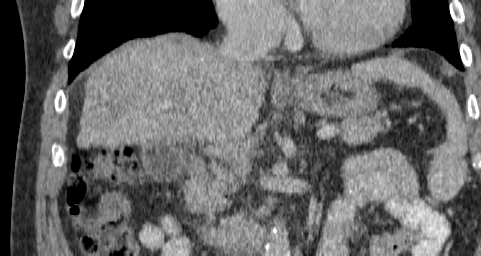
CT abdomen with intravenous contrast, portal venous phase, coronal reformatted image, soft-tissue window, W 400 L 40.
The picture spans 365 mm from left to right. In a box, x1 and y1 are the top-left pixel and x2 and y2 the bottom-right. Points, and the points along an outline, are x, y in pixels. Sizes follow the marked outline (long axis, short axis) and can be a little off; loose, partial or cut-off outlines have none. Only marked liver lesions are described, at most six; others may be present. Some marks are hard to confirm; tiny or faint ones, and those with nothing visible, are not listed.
Findings: Two marked liver lesions are seen on this plane. (1) Hypoattenuating lesion, in the right liver lobe, at (109, 112). (2) Hypoattenuating lesion, 0.9 x 0.7 cm, in the liver, within x1=170 y1=37 x2=181 y2=44. Lesion 2 is too small to characterize. Lesion 1 measures about 55 HU against about 75 HU in the liver around it.
Summary: Multiple liver lesions.